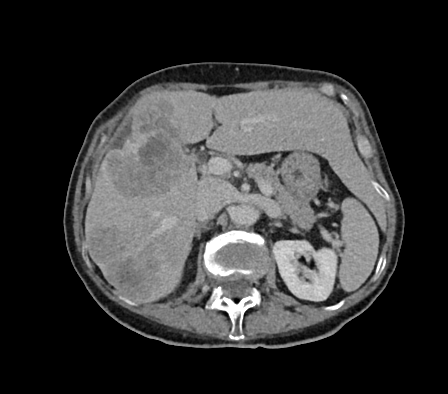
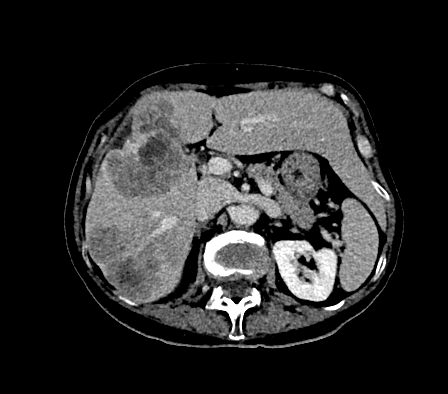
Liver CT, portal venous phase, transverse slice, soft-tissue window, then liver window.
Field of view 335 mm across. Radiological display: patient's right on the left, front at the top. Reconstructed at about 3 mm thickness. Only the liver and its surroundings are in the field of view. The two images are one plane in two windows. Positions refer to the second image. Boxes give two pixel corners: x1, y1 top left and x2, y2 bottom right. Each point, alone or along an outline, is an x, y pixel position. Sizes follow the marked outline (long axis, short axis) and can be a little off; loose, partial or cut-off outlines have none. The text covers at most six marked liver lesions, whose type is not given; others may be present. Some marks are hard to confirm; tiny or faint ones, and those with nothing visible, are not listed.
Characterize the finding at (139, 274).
Lobulated hypoattenuating lesion in the right hepatic lobe, about 6.7 x 3.6 cm overall. It is hypoattenuating to the liver parenchyma by about 25 HU (65 versus 90 HU). It could be a cluster of lesions or two adjacent lesions that have merged.
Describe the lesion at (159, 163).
Lobulated hypoattenuating lesion mainly in the right lobe, about 7.8 x 5.3 cm overall. It is hypoattenuating to the liver parenchyma by about 25 HU (65 versus 90 HU). Its outline is notched, as when neighboring lesions touch.